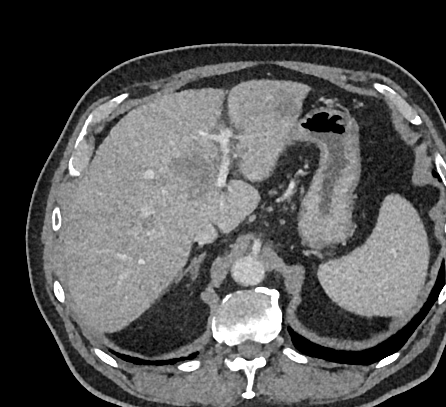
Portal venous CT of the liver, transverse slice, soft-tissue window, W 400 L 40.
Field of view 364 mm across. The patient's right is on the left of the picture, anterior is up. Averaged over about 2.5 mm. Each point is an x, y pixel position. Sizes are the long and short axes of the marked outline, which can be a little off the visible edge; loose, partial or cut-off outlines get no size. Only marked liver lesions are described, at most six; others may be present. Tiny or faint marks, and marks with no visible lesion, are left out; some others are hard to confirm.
FINDINGS: This slice shows four marked areas, which belong to three liver lesions. (1a) Lobulated hypoattenuating, poorly enhancing part in the liver, 47 by 40 mm overall, at (195, 165). (2) Hypoattenuating lesion in the left lobe, at (284, 107). (3) Hypoattenuating focal lesion, 8 by 6 mm, in the right hepatic lobe, at (146, 223). (1b) Hypoattenuating part in the left hepatic lobe, at (243, 150). At this size, lesion 3 is too small to characterize. Part 1a is hypoattenuating to the liver parenchyma by about 30 HU (60 versus 90 HU). Its outline is notched, as when neighboring lesions touch.
Conclusion: Multiple liver lesions in both lobes. All are hypoattenuating to the liver.